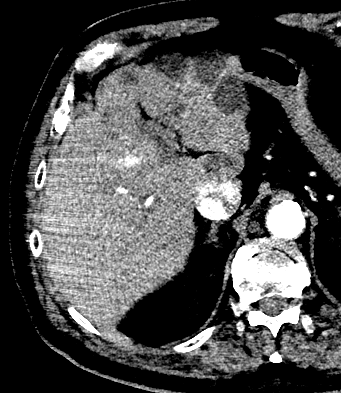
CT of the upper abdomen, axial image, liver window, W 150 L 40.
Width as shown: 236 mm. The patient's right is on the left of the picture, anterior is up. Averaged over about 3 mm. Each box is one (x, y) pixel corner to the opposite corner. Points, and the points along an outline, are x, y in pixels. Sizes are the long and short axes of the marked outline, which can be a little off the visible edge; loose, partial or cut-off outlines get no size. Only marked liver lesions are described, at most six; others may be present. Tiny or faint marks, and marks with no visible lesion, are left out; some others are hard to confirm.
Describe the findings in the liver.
This slice shows five marked areas, which belong to three liver lesions. (1a) Hypoattenuating part, 4.6 x 2.4 cm overall, mainly in the left lobe, abutting the liver capsule, within (199, 57) to (247, 113). (1b) 2.2 x 1.7 cm hypoattenuating part in the liver, within (155, 53) to (185, 76). (2) Hypoattenuating lesion, 2.0 x 1.6 cm, in the liver, within (205, 154) to (233, 175). (1c) Mildly hypoattenuating part in the liver, at (174, 111). (3) 0.9 cm hypoattenuating lesion in the right lobe, anteriorly, within (123, 72) to (135, 83).
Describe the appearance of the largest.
Part 1a is hypoattenuating to the liver parenchyma by about 40 HU (10 versus 50 HU). It could be a cluster of lesions or two adjacent lesions that have merged.